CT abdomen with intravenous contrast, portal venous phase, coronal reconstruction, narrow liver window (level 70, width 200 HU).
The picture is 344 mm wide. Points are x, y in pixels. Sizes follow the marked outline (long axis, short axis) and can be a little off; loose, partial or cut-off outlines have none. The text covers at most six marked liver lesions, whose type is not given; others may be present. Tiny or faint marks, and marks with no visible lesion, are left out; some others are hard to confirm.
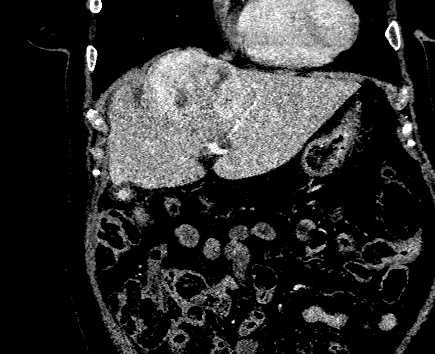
On this image: There is a large heterogeneously enhancing lesion in the liver. Its values run from about 45 to 145 HU. It lies at (181, 83).
IMPRESSION: Large heterogeneously enhancing lesion in the liver on this plane.